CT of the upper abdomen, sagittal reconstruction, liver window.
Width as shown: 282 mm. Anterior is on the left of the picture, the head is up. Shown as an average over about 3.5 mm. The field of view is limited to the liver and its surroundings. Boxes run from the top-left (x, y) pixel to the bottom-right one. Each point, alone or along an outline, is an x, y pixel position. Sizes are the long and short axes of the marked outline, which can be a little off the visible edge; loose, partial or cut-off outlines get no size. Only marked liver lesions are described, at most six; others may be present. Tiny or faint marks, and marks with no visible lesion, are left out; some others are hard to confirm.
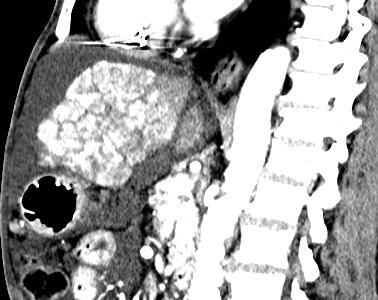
FINDINGS: Large hyperattenuating mass lesion in the left liver lobe. Its attenuation is about 90 HU; the adjacent liver is about 20 HU. It is heterogeneous. Position: (116, 117).
Summary: Large hyperattenuating mass lesion in the left liver lobe on this plane.